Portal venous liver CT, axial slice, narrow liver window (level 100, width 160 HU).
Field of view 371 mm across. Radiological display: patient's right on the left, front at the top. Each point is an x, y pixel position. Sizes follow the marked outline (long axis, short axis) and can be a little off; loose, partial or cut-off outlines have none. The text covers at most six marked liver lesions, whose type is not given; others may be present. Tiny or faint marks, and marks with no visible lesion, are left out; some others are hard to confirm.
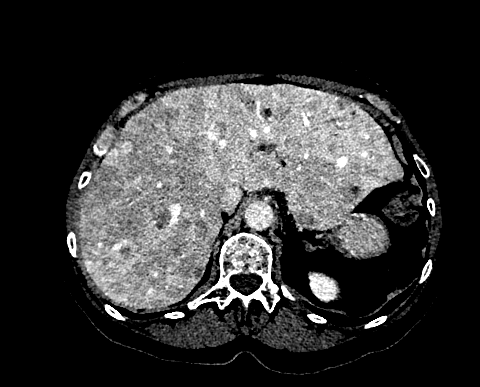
Description: This slice shows at least nine marked areas, which belong to at least eight liver lesions. (1) 18 by 15 mm rounded hypoattenuating lesion in the right hepatic lobe, at (161, 215). (2) Hypoattenuating lesion in the left liver lobe, at (238, 94). (3) Slightly hypoattenuating focal lesion in the liver, at (166, 117). (4) Hypoattenuating focal lesion, in the liver, at (190, 268). It is larger on the slices below. (5a) Round slightly hypoattenuating part, 11 by 10 mm, in the liver, at (200, 227). (6) Hypoattenuating lesion, in the left liver lobe, at (346, 187). Lesion 1 measures about 90 HU against about 115 HU in the liver around it.
Impression: Multiple liver lesions in both lobes. All are hypoattenuating to the liver.